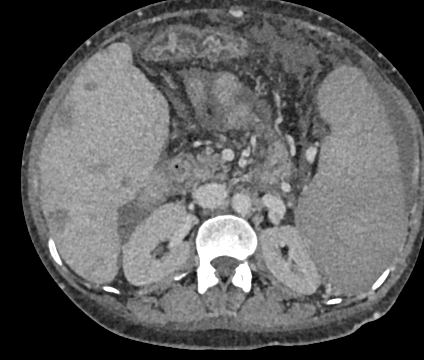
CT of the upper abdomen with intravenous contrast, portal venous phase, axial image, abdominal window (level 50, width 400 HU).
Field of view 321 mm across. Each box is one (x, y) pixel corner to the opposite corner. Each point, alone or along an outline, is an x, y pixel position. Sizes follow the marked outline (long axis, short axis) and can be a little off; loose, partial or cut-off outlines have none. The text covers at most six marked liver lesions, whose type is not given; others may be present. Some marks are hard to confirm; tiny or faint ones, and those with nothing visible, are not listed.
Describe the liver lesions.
At least five marked liver lesions are seen on this slice. (1) Poorly enhancing, hypoattenuating lesion, 21 x 16 mm, in the right liver lobe, toward the front, outline 63,102 68,102 73,106 73,115 75,122 69,129 63,129 58,127 54,121 55,110 57,106. (2) 18 x 16 mm rounded poorly enhancing, hypoattenuating lesion in the right hepatic lobe, outline 57,208 66,210 69,217 69,220 61,231 58,231 48,219 48,213. (3) 10 x 7 mm poorly enhancing, hypoattenuating lesion in the right lobe, toward the front, outline 91,81 96,84 96,88 93,90 85,89 84,85 87,82. (4) 9 mm hypoattenuating lesion in the right hepatic lobe, outline 124,176 130,179 130,184 128,186 123,186 121,184 121,179. (5) Hypoattenuating lesion in the right lobe, at (92, 167).
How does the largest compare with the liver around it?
Lesion 1 measures about 50 HU against about 95 HU in the liver around it.